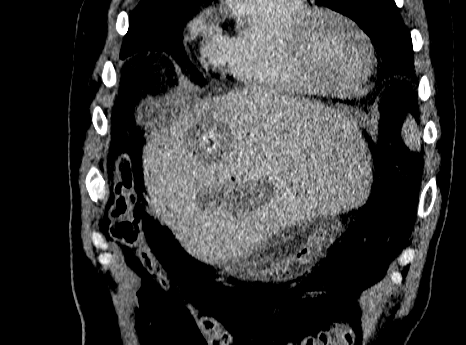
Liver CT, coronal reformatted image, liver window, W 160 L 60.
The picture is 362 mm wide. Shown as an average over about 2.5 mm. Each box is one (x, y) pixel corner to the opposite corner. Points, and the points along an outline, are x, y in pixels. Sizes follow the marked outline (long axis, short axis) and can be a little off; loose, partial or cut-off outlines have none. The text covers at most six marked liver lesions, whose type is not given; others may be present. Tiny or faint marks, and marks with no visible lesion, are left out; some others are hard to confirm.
One marked liver lesion appears as two separate parts on this plane. (1a) Large faintly hypoattenuating part, in the liver, at (207, 138). (1b) Hypoattenuating part, 62 by 28 mm, mainly in the left lobe, within (195, 180) to (273, 219). Part 1a's attenuation is about 50 HU; the adjacent liver is about 65 HU. It could be a cluster of lesions or two adjacent lesions that have merged.